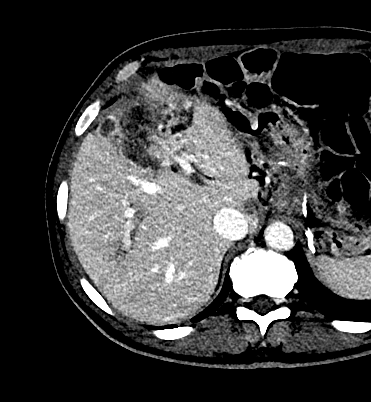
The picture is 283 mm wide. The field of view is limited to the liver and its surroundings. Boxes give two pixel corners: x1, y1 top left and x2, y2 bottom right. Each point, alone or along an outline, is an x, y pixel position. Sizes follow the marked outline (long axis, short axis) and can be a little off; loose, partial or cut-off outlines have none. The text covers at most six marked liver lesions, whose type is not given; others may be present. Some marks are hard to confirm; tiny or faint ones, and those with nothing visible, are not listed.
CT of the liver, portal venous phase, axial slice, narrow liver window (level 100, width 150 HU).
{"findings": "Three focal liver lesions are marked on this slice. (1) Large lobulated hypoattenuating lesion, mainly in the right lobe, at (142, 133). (2) Hypoattenuating lesion, in the right lobe, at (120, 253). It is larger on the slices below. (3) 7 mm hypoattenuating lesion in the liver, within x1=246 y1=202 x2=254 y2=209.", "appearance": "Lesion 1 measures about 65 HU against about 115 HU in the liver around it. It is partially enhancing, ranging from about 35 to 120 HU. It may consist of adjoining lesions.", "impression": "Three liver lesions on this slice. All are hypoattenuating to the liver."}